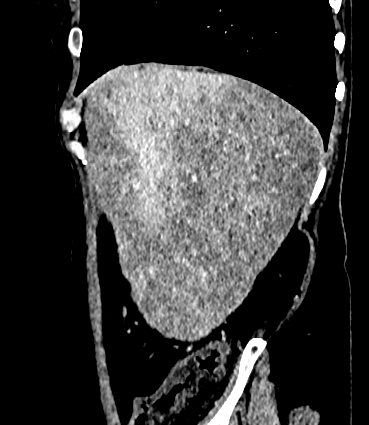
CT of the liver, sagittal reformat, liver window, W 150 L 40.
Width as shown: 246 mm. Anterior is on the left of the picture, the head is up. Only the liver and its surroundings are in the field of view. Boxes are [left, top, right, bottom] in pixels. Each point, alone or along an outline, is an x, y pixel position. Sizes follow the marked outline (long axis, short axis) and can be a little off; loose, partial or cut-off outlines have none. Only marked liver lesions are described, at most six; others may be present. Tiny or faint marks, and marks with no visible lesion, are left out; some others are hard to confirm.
Description: This plane shows at least two marked liver lesions. (1) Large lesion, in the right lobe, abutting the liver capsule, at (246, 245). (2) Large lobulated faintly hypoattenuating lesion, in the right lobe, at (104, 143).
Impression: Multiple liver lesions in the right lobe.